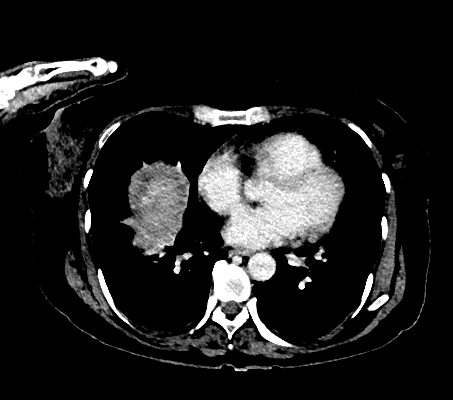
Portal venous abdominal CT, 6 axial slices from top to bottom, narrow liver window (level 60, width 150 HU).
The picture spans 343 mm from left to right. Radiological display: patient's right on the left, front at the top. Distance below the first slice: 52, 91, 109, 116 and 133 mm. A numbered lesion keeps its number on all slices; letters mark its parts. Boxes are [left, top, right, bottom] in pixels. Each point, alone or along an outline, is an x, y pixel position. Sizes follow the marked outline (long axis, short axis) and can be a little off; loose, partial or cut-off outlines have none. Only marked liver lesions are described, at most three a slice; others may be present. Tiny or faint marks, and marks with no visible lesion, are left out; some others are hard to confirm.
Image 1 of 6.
(1) A hypoattenuating lesion is seen in the right hepatic lobe. This slice passes near its upper end. It measures about 45 HU against about 65 HU in the liver around it. Location on the image: (140, 191).
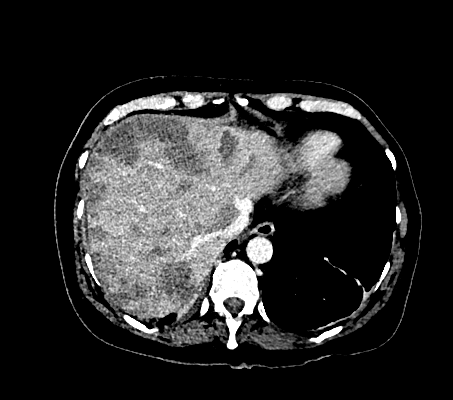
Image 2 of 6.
There are at least five marked areas on this slice; they are parts of at least two liver lesions. (1a) Hypoattenuating, poorly enhancing part in the liver, 88 x 36 mm overall, within [95, 117, 209, 175]. (1b) Large lobulated slightly hypoattenuating part, mostly in the right hepatic lobe, at (172, 278). (1c) Ovoid poorly enhancing, hypoattenuating part, 25 x 14 mm, in the left hepatic lobe, within [219, 132, 237, 164]. Part 1a's attenuation is about 50 HU; the adjacent liver is about 80 HU. It could be a cluster of lesions or two adjacent lesions that have merged.
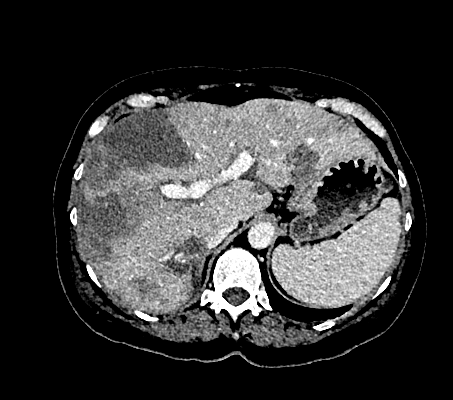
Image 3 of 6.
This slice shows at least six marked areas, which belong to at least four liver lesions. (1a) 82 x 46 mm hypoattenuating, poorly enhancing part in the liver, within [86, 111, 193, 184]. (1b) Large hypoattenuating part in the right hepatic lobe, at (113, 217). (1c) Oval hypoattenuating part, 35 x 24 mm, in the liver, within [164, 237, 203, 275]. Part 1a is hypoattenuating to the liver parenchyma by about 35 HU (40 versus 75 HU).
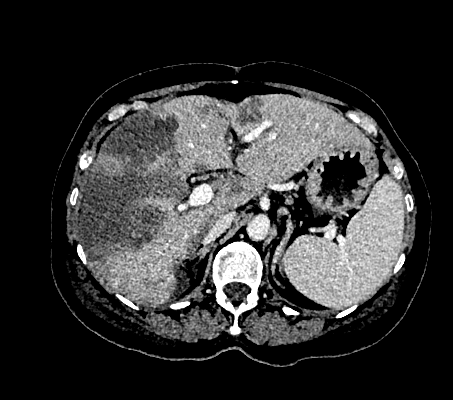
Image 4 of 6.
This slice shows at least two marked liver lesions. (1) 129 x 67 mm hypoattenuating, poorly enhancing mass mainly in the right lobe, within [76, 110, 180, 268]. (2) Hypoattenuating, poorly enhancing focal lesion, 25 x 19 mm, in the left hepatic lobe, abutting the liver capsule, within [236, 97, 262, 125]. Lesion 1's attenuation is about 35 HU; the adjacent liver is about 75 HU.
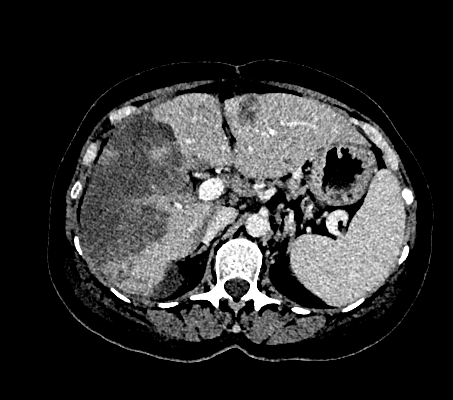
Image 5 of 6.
This slice shows at least two marked liver lesions. (1) Poorly enhancing, hypoattenuating mass lesion, 132 x 72 mm overall, mostly in the right hepatic lobe, within [78, 111, 188, 282]. (2) Ovoid hypoattenuating, poorly enhancing lesion, 23 x 17 mm, in the left hepatic lobe, within [238, 95, 259, 123]. Lesion 1's attenuation is about 35 HU; the adjacent liver is about 75 HU. It may consist of adjoining lesions.
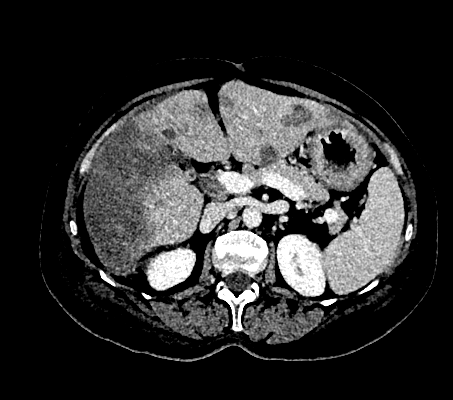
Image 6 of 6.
There are at least six marked areas on this slice; they are parts of at least five liver lesions. (1a) Lobulated poorly enhancing, hypoattenuating part, 111 x 55 mm overall, mostly in the right hepatic lobe, subcapsular, within [85, 126, 173, 271]. (3) 22 x 16 mm oval poorly enhancing, hypoattenuating lesion in the left hepatic lobe, within [283, 104, 311, 125]. (4) 17 x 15 mm hypoattenuating, poorly enhancing focal lesion in the left hepatic lobe, within [259, 145, 278, 166]. Part 1a's attenuation is about 35 HU; the adjacent liver is about 70 HU. It could be a cluster of lesions or two adjacent lesions that have merged.
Conclusion: The scan holds more than 15 marked liver lesions in both lobes.